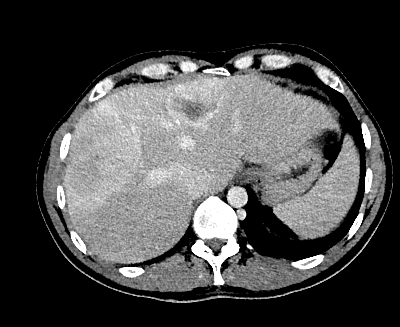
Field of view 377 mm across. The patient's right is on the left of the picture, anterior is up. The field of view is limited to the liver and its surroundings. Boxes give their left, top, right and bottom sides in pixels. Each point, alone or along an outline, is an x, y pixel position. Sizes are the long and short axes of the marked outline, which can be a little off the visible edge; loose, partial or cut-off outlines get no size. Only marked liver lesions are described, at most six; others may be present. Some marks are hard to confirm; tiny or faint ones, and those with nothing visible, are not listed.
Portal venous liver CT, axial image, narrow liver window (level 60, width 160 HU).
Description: There is a hypoattenuating lesion mainly in the left lobe. Its attenuation is about 70 HU; the adjacent liver is about 100 HU. Location on the image: (193, 108).
Summary: Hypoattenuating lesion mainly in the left lobe on this slice.